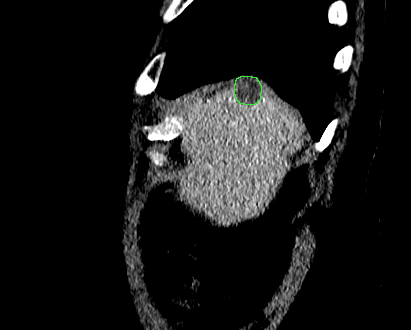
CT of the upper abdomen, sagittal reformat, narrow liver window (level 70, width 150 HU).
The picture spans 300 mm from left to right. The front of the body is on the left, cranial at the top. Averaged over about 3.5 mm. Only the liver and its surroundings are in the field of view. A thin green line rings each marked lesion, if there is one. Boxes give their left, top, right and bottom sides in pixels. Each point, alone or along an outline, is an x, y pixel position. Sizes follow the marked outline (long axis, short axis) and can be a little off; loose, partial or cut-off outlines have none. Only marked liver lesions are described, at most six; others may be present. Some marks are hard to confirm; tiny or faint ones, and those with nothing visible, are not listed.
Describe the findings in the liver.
A round hypoattenuating focal lesion is seen in the right lobe, abutting the liver capsule; it measures about 22 by 20 mm on this plane.
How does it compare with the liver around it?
It is hypoattenuating to the liver parenchyma by about 45 HU (35 versus 80 HU).